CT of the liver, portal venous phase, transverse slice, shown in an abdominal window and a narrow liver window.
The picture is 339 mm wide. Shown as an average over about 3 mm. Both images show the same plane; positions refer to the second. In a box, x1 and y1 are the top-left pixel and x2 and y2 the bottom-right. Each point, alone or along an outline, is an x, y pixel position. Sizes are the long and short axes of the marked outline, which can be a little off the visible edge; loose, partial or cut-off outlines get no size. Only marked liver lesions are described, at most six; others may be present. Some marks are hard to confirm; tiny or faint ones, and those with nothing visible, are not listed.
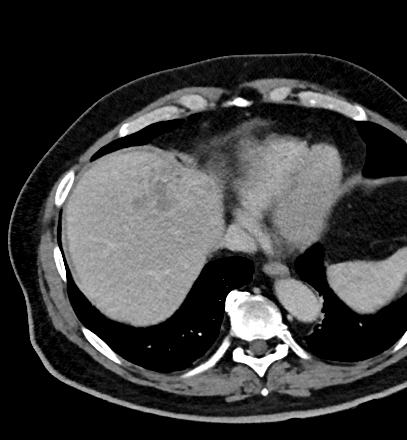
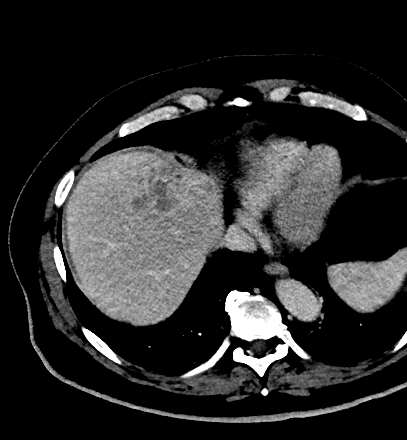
Hypoattenuating lesion mostly in the right hepatic lobe. This slice passes near its upper end. It measures about 75 HU against about 100 HU in the liver around it. Its outline is notched, as when neighboring lesions touch. It lies at (159, 194).